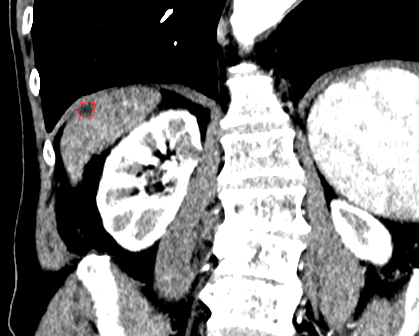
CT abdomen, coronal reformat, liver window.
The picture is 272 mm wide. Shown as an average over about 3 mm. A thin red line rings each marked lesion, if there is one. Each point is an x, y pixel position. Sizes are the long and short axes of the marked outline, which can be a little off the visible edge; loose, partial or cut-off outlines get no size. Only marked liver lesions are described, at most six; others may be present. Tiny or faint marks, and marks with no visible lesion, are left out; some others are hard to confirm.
A hypoattenuating lesion is seen in the right liver lobe; it measures about 12 by 10 mm on this plane. It is hypoattenuating to the liver parenchyma by about 50 HU (0 versus 50 HU).